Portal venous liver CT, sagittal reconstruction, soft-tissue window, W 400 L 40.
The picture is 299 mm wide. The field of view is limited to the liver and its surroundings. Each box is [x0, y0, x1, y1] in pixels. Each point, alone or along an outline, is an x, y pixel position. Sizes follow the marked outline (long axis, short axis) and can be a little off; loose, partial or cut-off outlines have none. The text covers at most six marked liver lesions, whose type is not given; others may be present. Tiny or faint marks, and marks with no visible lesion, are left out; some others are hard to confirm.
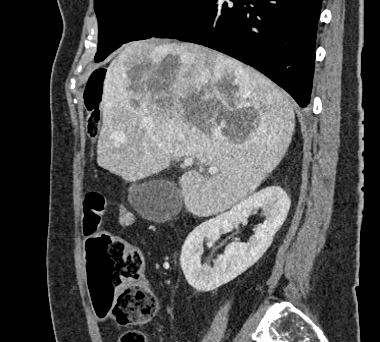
{"findings": "Large lobulated hypoattenuating lesion in the liver.", "appearance": "It measures about 70 HU against about 115 HU in the liver around it. It enhances only in part, measuring from about 20 to 140 HU. It may consist of adjoining lesions.", "position": "It lies at (166, 85).", "impression": "Large lobulated hypoattenuating lesion in the liver."}